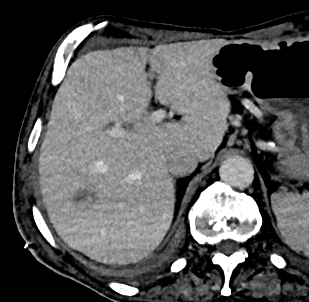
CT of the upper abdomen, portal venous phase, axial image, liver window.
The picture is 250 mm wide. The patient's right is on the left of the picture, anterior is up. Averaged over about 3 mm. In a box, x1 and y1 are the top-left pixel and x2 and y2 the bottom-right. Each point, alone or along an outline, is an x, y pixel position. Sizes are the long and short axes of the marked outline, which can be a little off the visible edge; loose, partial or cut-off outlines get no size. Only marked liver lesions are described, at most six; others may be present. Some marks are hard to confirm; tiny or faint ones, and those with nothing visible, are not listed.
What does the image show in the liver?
There is a hypoattenuating lesion in the right lobe.
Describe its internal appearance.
It is hypoattenuating to the liver parenchyma by about 30 HU (75 versus 105 HU).
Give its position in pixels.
Position: (86, 196).